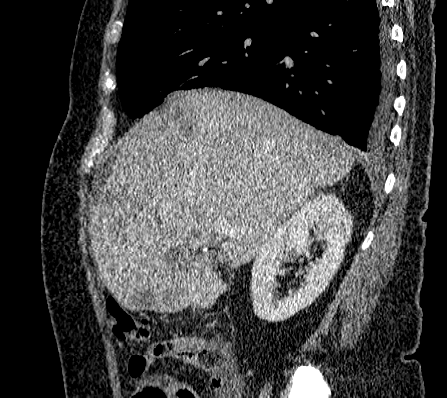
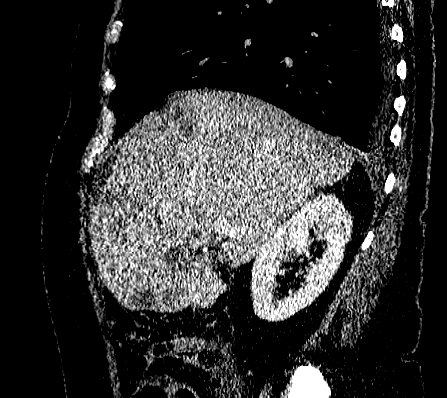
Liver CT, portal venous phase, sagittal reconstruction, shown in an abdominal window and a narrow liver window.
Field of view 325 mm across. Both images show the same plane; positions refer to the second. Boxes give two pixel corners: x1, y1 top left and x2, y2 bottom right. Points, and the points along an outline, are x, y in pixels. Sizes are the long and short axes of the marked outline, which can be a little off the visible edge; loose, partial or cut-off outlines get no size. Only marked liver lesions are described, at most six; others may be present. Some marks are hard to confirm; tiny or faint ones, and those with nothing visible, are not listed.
- Findings: There are at least seven marked areas on this plane; they are parts of at least six liver lesions. (1) Hypoattenuating lesion in the liver, subcapsular, at (159, 133). (2) Lobulated hypoattenuating mass, in the liver, at (182, 258). (3) Mass with heterogeneous contrast enhancement in the liver, at (231, 140). (4) Heterogeneously enhancing lesion in the liver, at (125, 205). Only its margin lies in this plane. (5) Faintly hypoattenuating focal lesion, in the right liver lobe, posteriorly, at (319, 144). (6a) 18 x 16 mm rounded hypoattenuating part in the liver, abutting the liver capsule, outline 141,286 150,289 153,293 154,299 151,306 141,307 139,309 138,307 132,305 131,297 135,290 140,288.
- Appearance: Lesion 1 measures about 65 HU against about 85 HU in the liver around it.
- Impression: Multiple liver lesions.